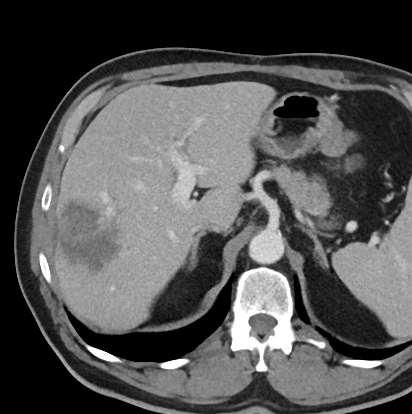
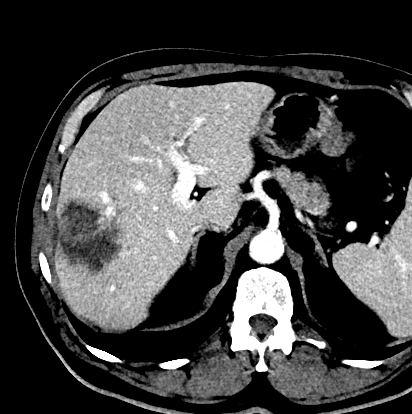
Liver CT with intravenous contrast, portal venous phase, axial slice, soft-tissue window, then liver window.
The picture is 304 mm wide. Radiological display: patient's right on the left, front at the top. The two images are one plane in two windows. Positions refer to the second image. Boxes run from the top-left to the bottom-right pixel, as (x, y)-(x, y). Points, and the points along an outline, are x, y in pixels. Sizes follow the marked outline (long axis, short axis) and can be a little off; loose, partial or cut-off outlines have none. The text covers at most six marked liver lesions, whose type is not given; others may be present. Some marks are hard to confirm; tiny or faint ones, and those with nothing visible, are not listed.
On this image: This slice shows a poorly enhancing, hypoattenuating lesion in the right lobe. It is hypoattenuating to the liver parenchyma by about 55 HU (40 versus 95 HU). Location on the image: (81, 235).
Impression: Poorly enhancing, hypoattenuating lesion in the right lobe.